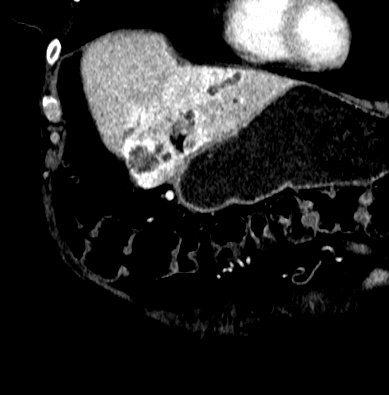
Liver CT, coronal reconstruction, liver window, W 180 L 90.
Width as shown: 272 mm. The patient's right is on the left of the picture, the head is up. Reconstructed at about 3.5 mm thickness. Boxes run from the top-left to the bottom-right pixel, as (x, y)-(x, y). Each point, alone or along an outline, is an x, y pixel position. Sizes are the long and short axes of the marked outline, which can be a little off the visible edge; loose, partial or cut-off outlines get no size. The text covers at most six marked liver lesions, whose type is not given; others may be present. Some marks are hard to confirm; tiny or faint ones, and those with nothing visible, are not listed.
- Findings: Two marked liver lesions are seen on this plane. (1) Hypoattenuating mass in the liver, at (144, 158). (2) Hypoattenuating lesion in the left liver lobe, at (236, 76).
- Appearance: Lesion 1 measures about 75 HU against about 125 HU in the liver around it. It is heterogeneous, ranging from about 45 to 150 HU.
- Impression: Multiple liver lesions.